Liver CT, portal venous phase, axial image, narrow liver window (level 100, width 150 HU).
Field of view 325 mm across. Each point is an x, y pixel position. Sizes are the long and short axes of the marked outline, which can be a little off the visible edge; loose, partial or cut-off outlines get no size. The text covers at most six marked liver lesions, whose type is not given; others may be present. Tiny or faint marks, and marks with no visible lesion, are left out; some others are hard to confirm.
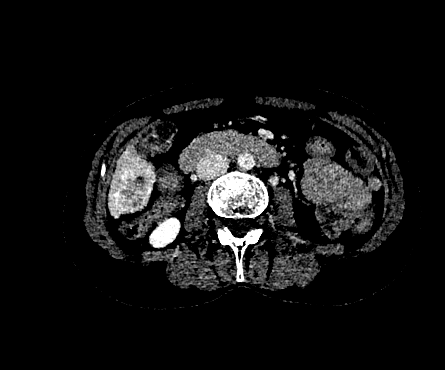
A lesion with heterogeneous contrast enhancement is seen in the right lobe. It is larger on the slices above. Its values run from about 65 to 140 HU. It lies at (140, 179).